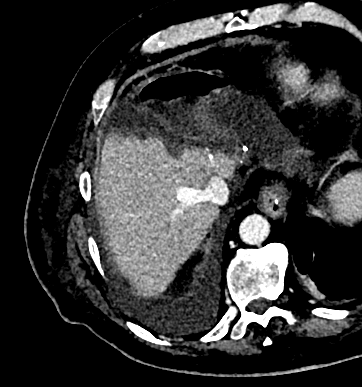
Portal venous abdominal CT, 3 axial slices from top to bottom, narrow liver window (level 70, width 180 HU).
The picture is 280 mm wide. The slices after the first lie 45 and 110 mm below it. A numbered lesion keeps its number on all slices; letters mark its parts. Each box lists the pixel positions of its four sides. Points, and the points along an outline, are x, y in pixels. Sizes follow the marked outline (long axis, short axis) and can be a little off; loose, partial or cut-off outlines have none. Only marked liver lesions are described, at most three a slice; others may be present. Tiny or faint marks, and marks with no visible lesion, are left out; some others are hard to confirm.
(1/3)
No liver lesion is outlined on this slice. The liver measures about 90 HU.
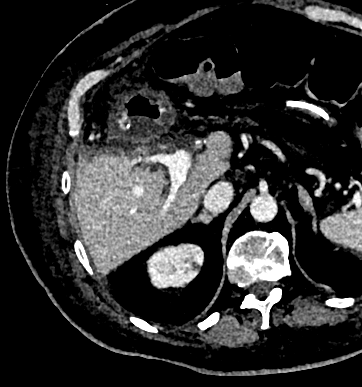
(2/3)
No liver lesion is outlined on this slice. The liver measures about 90 HU.
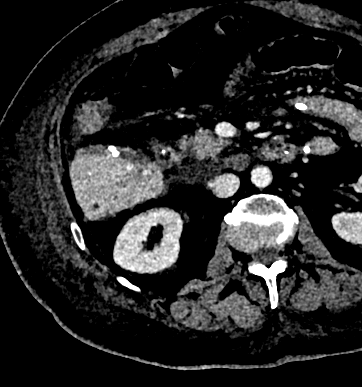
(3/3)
(1) This slice shows a hypoattenuating lesion in the right hepatic lobe, about 6 mm. It is too small to characterize. Its bounding box is left=91, top=203, right=99, bottom=209.
Impression: One liver lesion is marked in the scan in the right lobe.